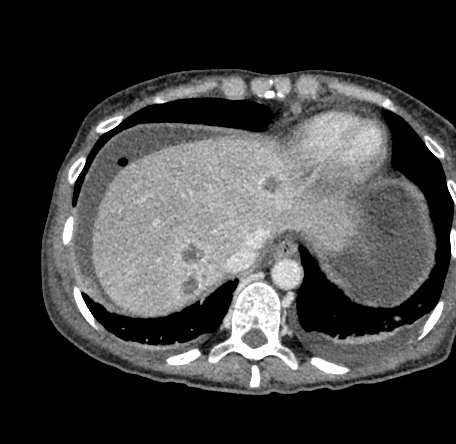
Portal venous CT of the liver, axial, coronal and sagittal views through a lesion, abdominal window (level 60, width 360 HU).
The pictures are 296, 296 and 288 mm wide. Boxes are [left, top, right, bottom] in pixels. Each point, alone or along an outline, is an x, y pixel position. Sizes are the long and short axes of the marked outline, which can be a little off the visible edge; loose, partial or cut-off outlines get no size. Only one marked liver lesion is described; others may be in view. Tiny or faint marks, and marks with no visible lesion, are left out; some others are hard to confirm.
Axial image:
There is a round hypoattenuating lesion in the left hepatic lobe, measuring about 13 by 11 mm. It measures about 60 HU against about 125 HU in the liver around it. It is well defined. Its bounding box is [263, 176, 282, 192].
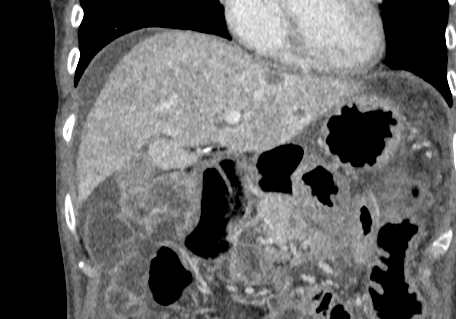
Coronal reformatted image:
13 by 11 mm. It lies within [264, 68, 283, 85].
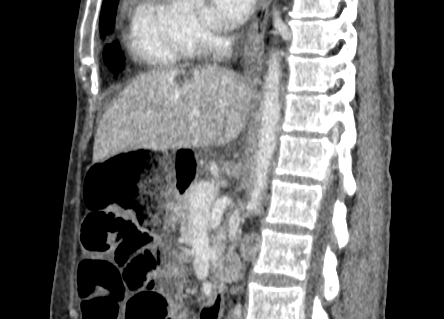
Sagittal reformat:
14 by 11 mm. Location on the image: [175, 68, 192, 87].
Summary: The lesion has a longest axial diameter of 13 mm over all slices, spans 13 mm from top to bottom and holds about 0.92 mL.